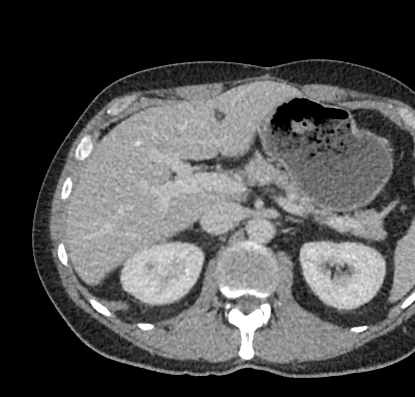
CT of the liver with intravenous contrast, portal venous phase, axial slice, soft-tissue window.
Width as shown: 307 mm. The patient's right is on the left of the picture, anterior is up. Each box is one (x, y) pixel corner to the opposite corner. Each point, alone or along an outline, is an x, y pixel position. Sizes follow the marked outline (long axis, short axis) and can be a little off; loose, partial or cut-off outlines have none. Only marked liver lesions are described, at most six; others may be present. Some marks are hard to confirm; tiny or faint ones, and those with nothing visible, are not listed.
- Findings: A hyperattenuating lesion is seen in the right hepatic lobe, toward the front. This slice passes near its upper end.
- Position: (138, 143).
- Impression: Hyperattenuating lesion in the right hepatic lobe.